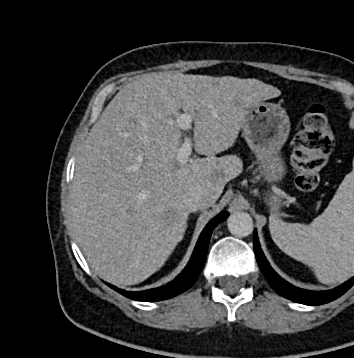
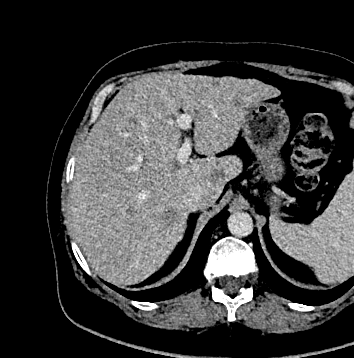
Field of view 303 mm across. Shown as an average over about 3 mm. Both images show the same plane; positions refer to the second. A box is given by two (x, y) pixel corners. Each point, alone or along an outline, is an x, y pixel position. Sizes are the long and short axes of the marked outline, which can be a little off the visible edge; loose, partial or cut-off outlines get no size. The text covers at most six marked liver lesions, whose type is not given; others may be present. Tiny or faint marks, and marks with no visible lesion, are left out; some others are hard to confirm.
CT of the liver with intravenous contrast, portal venous phase, axial slice, soft-tissue window, then liver window.
- Findings: This slice shows at least three marked liver lesions. (1) Hypoattenuating lesion, 2.0 x 1.6 cm, in the right liver lobe, outline (168, 207) (175, 209) (177, 212) (177, 220) (172, 225) (169, 226) (161, 223) (155, 217) (157, 214). (2) Round hypoattenuating lesion, 1.4 x 1.2 cm, in the liver, outline (214, 170) (222, 170) (224, 173) (224, 179) (219, 182) (212, 182) (210, 179) (210, 175). (3) 0.5 cm hypoattenuating lesion in the left liver lobe, within (213, 81)-(218, 85). At this size, lesion 3 is too small to characterize.
- Appearance: Lesion 1 measures about 60 HU against about 80 HU in the liver around it.
- Impression: Multiple liver lesions in both lobes, up to 2.0 cm here. All are hypoattenuating to the liver.